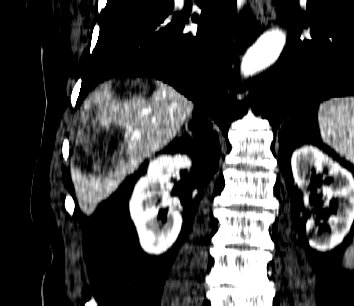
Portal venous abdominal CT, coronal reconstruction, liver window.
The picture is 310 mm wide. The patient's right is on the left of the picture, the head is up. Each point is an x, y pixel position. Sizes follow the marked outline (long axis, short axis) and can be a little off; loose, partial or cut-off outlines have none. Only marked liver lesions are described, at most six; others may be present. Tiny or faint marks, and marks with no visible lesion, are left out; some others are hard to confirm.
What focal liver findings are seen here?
Two focal liver lesions are marked on this plane. (1) Hypoattenuating lesion, 64 by 51 mm, in the right lobe, at (100, 150). (2) 42 by 23 mm hypoattenuating lesion in the right liver lobe, at (124, 87).
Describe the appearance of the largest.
Lesion 1's attenuation is about 55 HU; the adjacent liver is about 120 HU. It enhances only in part, measuring from about 20 to 90 HU.